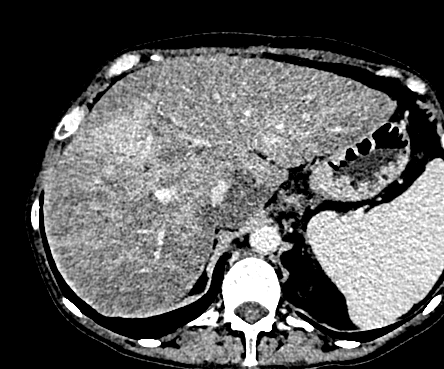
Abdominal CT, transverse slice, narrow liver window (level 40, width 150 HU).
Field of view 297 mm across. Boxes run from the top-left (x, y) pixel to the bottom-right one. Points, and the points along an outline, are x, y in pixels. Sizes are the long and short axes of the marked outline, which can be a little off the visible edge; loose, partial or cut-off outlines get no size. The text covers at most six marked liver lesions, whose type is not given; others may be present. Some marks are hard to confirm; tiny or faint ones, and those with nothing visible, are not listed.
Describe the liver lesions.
There are at least four marked areas on this slice; they are parts of at least two liver lesions. (1a) Large lobulated heterogeneous part, in the right liver lobe, at (150, 292). (1b) Lobulated hypoattenuating part, 4.0 x 2.9 cm overall, in the liver, within (208, 170) to (262, 225). (2a) Mildly hypoattenuating part, in the liver, subcapsular, at (122, 98). (2b) Slightly hypoattenuating part in the liver, at (174, 152).
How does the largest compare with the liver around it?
Part 1a could be a cluster of lesions or two adjacent lesions that have merged.